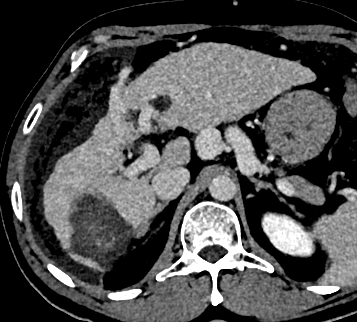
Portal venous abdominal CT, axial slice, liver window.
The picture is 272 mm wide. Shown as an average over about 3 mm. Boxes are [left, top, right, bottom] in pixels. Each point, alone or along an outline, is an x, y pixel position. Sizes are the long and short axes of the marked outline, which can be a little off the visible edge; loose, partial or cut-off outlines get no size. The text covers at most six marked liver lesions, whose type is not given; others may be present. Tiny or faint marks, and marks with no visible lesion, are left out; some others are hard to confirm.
Description: Two marked liver lesions are seen on this slice. (1) Hypoattenuating, poorly enhancing mass, in the right lobe, posteriorly, at (99, 236). (2) Hypoattenuating lesion, 15 x 12 mm, in the liver, within [151, 96, 170, 111]. Lesion 1's attenuation is about 45 HU; the adjacent liver is about 105 HU.
IMPRESSION: Multiple liver lesions.